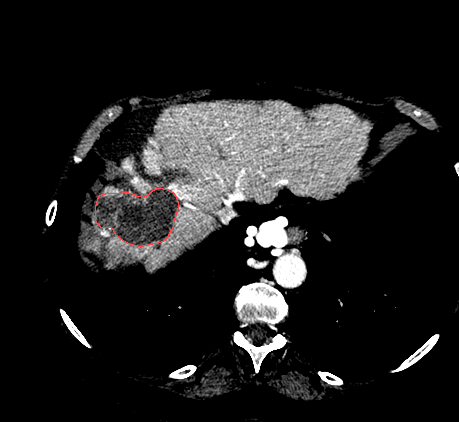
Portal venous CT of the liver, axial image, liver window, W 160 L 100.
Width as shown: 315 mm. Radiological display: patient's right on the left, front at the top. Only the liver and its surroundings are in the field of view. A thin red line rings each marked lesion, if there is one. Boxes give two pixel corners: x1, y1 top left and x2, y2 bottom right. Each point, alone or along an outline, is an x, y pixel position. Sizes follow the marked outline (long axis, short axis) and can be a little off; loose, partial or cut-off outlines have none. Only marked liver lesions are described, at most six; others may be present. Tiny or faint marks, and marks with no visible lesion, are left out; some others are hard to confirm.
- Findings: A hypoattenuating, poorly enhancing mass lesion is seen in the right liver lobe; it measures about 57 by 37 mm on this slice.
- Appearance: It is hypoattenuating to the liver parenchyma by about 60 HU (55 versus 115 HU). Its margin is well defined.
- Impression: Hypoattenuating, poorly enhancing mass lesion in the right liver lobe, 5.7 cm on this slice.